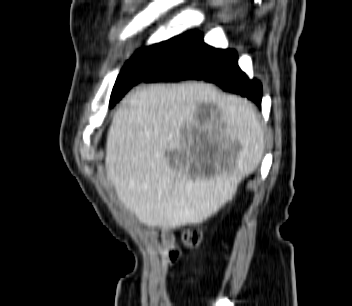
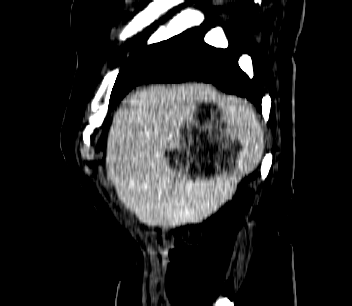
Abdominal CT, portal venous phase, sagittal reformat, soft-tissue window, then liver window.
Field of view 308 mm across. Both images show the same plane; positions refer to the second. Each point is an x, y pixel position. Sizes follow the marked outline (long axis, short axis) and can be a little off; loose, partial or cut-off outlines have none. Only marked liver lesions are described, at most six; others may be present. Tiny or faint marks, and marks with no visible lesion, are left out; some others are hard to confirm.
FINDINGS: A hypoattenuating mass is seen in the right lobe; it measures about 7.0 x 6.2 cm on this plane. It is hypoattenuating to the liver parenchyma by about 65 HU (55 versus 120 HU). It is partially enhancing, ranging from about 25 to 85 HU. It is well circumscribed.
Conclusion: Hypoattenuating mass in the right lobe, 7.0 cm on this plane.